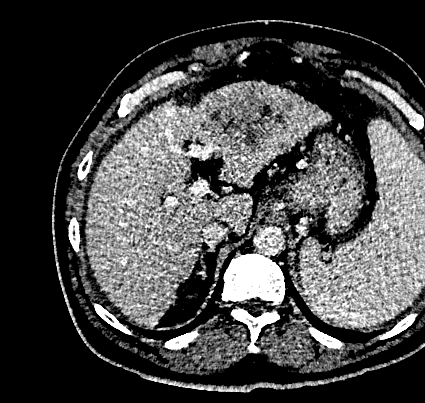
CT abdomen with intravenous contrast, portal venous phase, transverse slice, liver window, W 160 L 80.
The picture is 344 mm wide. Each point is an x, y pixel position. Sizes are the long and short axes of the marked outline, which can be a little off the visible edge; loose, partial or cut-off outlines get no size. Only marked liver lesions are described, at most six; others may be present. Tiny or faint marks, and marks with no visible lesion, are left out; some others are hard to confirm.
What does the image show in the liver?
A hypoattenuating mass is seen in the left liver lobe; it measures about 74 x 56 mm on this slice.
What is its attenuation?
It measures about 75 HU against about 100 HU in the liver around it. It is partially enhancing, ranging from about 30 to 110 HU.